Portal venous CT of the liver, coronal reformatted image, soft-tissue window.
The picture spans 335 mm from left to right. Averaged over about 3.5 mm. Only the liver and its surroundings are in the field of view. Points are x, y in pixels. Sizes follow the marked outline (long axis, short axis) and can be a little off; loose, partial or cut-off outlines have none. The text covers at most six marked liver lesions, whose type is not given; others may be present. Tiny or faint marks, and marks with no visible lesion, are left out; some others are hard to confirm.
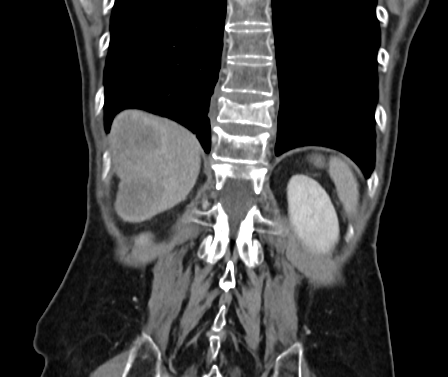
One marked liver lesion appears as at least two separate parts on this plane. (1a) Hypoattenuating part in the right lobe, at (135, 138). (1b) 37 x 32 mm round hypoattenuating part in the right liver lobe, at (142, 193). Part 1a is hypoattenuating to the liver parenchyma by about 25 HU (60 versus 85 HU).